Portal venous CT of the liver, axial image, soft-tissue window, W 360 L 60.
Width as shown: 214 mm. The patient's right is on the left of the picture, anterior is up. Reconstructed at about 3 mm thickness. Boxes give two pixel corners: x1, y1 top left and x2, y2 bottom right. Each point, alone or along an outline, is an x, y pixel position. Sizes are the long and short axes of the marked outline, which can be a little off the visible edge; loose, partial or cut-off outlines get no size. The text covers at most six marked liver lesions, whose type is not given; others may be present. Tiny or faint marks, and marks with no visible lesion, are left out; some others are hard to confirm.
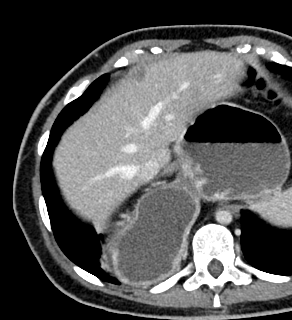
{"findings": "A hypoattenuating lesion is seen in the liver; it measures about 1.0 x 1.0 cm on this slice.", "appearance": "Its attenuation is about 65 HU; the adjacent liver is about 110 HU.", "position": "Its edge follows 140,67 144,69 145,75 142,79 138,80 133,76 133,72.", "impression": "Hypoattenuating lesion, 1.0 cm, in the liver."}